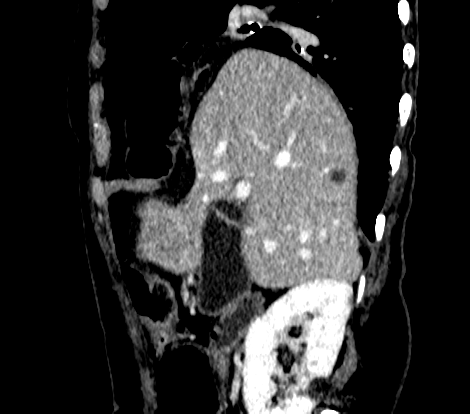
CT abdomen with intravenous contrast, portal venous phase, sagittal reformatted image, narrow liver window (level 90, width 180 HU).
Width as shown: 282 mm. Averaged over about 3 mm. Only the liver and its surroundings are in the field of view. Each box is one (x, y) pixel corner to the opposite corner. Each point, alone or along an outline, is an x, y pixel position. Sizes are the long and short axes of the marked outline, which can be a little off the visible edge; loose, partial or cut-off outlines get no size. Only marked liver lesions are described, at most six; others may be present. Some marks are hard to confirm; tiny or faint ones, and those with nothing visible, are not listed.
FINDINGS: Two focal liver lesions are marked on this plane. (1) Mildly hypoattenuating lesion in the right liver lobe, at (167, 243). Only its margin lies in this plane. (2) 11 x 10 mm round poorly enhancing, hypoattenuating lesion in the right lobe, within (330, 168) to (346, 182). Lesion 1 is hypoattenuating to the liver parenchyma by about 10 HU (90 versus 100 HU).
IMPRESSION: Two liver lesions in the right lobe on this plane.